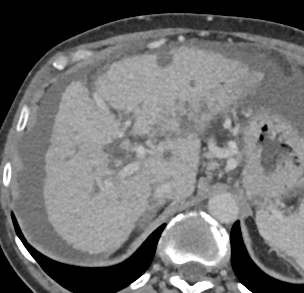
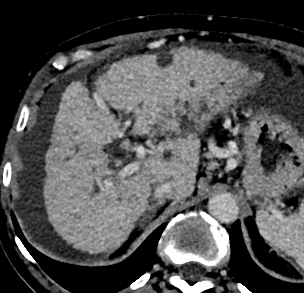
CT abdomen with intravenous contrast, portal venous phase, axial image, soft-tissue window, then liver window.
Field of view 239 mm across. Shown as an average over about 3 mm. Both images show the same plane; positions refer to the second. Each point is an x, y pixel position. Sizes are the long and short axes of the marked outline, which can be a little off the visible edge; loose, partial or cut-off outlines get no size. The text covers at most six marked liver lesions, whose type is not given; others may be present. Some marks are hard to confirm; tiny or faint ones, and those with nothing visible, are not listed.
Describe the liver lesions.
There are at least four marked areas on this slice; they are parts of at least three liver lesions. (1a) Hypoattenuating part, mostly in the left hepatic lobe, at (189, 123). (2) Rounded hypoattenuating lesion, 15 by 13 mm, in the left lobe, at (164, 58). (1b) 7 mm hypoattenuating part in the liver, at (167, 155). (3) 5 mm hypoattenuating lesion in the left lobe, at (192, 83). Lesion 3 is too small to characterize.
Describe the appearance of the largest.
Part 1a is hypoattenuating to the liver parenchyma by about 35 HU (50 versus 85 HU). It is partially enhancing, ranging from about 25 to 80 HU.